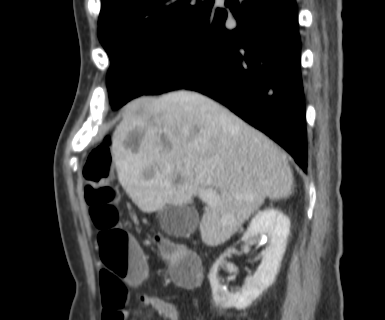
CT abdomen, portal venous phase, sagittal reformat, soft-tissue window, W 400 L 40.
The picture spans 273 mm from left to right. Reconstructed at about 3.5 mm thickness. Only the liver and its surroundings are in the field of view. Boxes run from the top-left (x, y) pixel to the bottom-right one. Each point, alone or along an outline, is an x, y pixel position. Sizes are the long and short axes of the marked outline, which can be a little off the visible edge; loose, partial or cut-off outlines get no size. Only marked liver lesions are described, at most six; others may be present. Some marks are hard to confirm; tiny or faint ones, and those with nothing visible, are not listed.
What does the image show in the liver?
A large lobulated heterogeneously enhancing mass is seen in the liver.
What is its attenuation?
Its values run from about 45 to 120 HU. It could be a cluster of lesions or two adjacent lesions that have merged.
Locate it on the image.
Position: (166, 131).